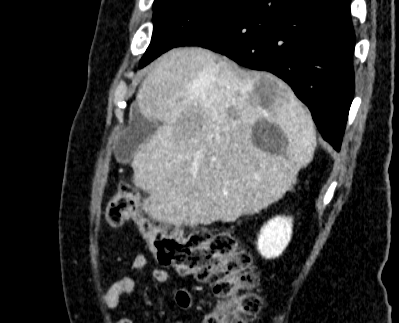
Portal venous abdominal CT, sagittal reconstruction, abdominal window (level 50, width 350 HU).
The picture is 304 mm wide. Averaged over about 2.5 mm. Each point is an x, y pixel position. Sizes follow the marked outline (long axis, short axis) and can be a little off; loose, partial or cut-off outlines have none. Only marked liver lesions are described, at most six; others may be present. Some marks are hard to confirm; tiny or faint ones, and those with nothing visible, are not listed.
Four focal liver lesions are marked on this plane. (1) Hypoattenuating mass, 34 x 24 mm, in the right liver lobe, toward the back, at (267, 136). (2) 30 x 27 mm rounded hypoattenuating mass in the right lobe, toward the back, abutting the liver capsule, at (268, 93). (3) Oval hypoattenuating lesion, 33 x 21 mm, in the right lobe, at (191, 122). (4) 13 x 10 mm hypoattenuating lesion in the right liver lobe, at (232, 112). Lesion 1 measures about 25 HU against about 115 HU in the liver around it. It is well circumscribed.